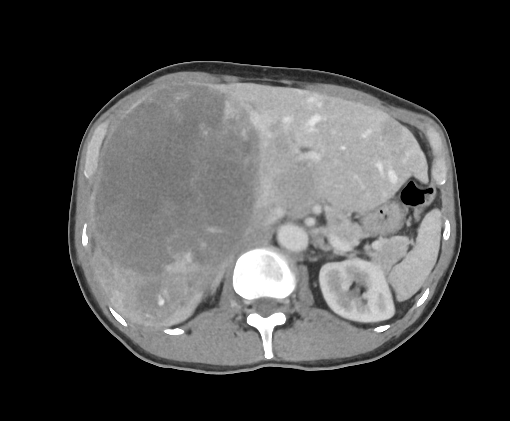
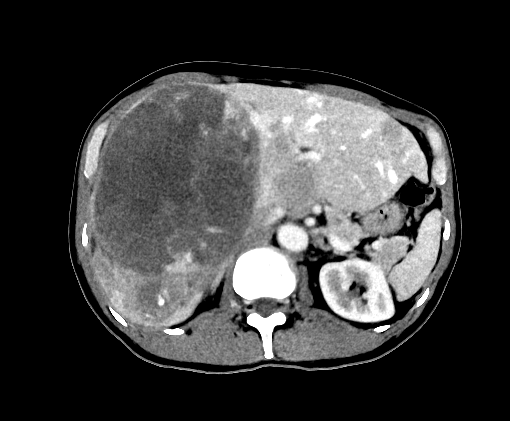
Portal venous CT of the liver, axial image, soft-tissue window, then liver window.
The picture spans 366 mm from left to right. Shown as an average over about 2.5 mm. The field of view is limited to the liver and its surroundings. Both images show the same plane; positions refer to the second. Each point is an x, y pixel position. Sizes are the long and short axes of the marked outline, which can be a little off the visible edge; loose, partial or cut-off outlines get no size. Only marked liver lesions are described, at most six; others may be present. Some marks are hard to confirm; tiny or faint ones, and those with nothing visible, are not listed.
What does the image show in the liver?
Four marked liver lesions are seen on this slice. (1) Large poorly enhancing, hypoattenuating mass, in the liver, at (179, 178). (2) 3.2 x 3.2 cm round hypoattenuating mass lesion mostly in the left hepatic lobe, at (296, 190). (3) Hypoattenuating lesion in the left lobe, at (281, 143). This slice passes near its upper end. (4) Rounded faintly hypoattenuating lesion, in the left hepatic lobe, at (391, 134). It is larger on the slices above.
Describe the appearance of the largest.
Lesion 1 is hypoattenuating to the liver parenchyma by about 45 HU (45 versus 90 HU).